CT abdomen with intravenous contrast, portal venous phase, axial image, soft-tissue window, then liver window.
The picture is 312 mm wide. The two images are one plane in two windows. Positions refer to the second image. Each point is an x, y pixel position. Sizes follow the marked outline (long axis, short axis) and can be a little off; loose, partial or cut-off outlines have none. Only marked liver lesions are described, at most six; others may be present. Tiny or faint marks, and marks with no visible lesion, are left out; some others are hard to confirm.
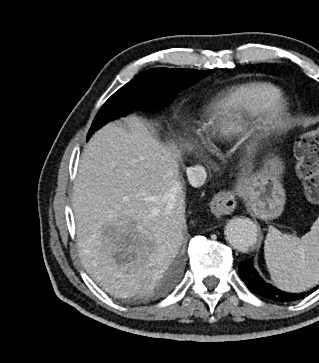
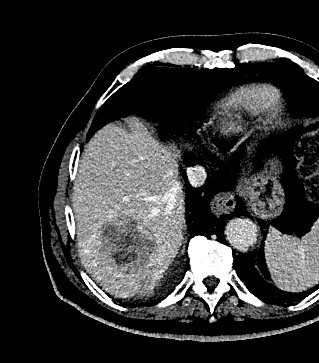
Large hypoattenuating mass in the right liver lobe. It measures about 75 HU against about 100 HU in the liver around it. Location on the image: (130, 247).